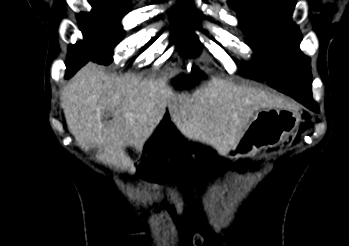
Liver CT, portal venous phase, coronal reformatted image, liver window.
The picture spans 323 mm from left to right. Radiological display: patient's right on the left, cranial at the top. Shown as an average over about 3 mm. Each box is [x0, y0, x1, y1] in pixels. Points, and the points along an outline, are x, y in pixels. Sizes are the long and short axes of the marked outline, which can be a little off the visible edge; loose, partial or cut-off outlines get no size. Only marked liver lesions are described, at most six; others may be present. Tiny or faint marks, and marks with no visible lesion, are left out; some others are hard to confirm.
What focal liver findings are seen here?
This plane shows two marked liver lesions. (1) Hypoattenuating focal lesion, 14 by 13 mm, in the liver, outline 104,109 110,109 113,111 112,119 106,123 101,120 101,112. (2) 15 by 10 mm ovoid poorly enhancing, hypoattenuating lesion in the right lobe, outline 91,147 98,147 102,151 98,153 97,155 90,157 87,155 86,152.
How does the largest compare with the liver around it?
Lesion 1 measures about 80 HU against about 110 HU in the liver around it.